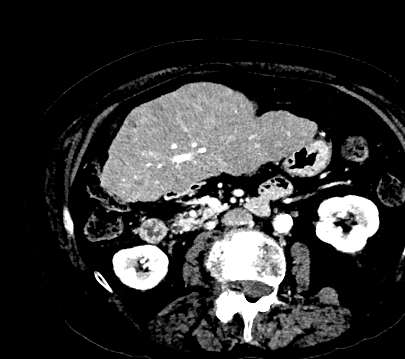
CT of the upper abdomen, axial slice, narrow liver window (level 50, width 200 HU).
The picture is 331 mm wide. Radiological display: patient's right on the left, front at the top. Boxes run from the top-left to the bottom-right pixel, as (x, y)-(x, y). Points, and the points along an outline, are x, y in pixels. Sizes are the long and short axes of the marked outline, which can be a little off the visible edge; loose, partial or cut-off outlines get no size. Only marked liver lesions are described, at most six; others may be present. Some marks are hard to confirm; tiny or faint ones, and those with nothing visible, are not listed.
Description: Hypoattenuating lesion in the right liver lobe, about 6 by 4 mm. At this size it is too small to characterize. Its outline runs through (130, 121) (133, 121) (135, 125) (134, 126) (131, 125) (129, 122).
IMPRESSION: Hypoattenuating lesion, 6 mm, in the right liver lobe.